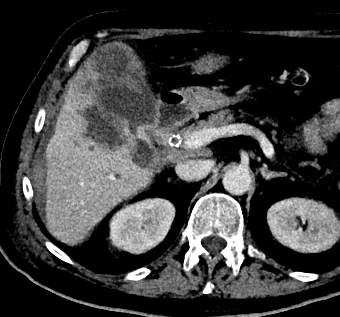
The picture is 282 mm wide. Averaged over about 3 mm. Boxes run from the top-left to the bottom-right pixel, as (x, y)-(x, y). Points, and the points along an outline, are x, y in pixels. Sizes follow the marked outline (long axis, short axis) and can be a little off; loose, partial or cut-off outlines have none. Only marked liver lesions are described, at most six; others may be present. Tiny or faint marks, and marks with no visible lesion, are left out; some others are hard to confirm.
Liver CT with intravenous contrast, portal venous phase, axial slice, liver window.
This slice shows two marked areas that join into one lesion outside it. (1a) 89 by 64 mm hypoattenuating part mainly in the right lobe, outline (108, 44) (121, 44) (131, 50) (146, 85) (160, 101) (156, 120) (138, 126) (130, 134) (126, 144) (113, 150) (95, 145) (85, 137) (86, 123) (82, 114) (92, 99) (81, 90) (81, 85) (96, 77) (90, 68) (91, 58) (99, 48). (1b) 22 by 16 mm oval hypoattenuating part mainly in the right lobe, outline (135, 141) (144, 141) (149, 145) (152, 150) (152, 158) (149, 162) (144, 162) (133, 155) (132, 145) (133, 142). Part 1a is hypoattenuating to the liver parenchyma by about 60 HU (30 versus 90 HU).